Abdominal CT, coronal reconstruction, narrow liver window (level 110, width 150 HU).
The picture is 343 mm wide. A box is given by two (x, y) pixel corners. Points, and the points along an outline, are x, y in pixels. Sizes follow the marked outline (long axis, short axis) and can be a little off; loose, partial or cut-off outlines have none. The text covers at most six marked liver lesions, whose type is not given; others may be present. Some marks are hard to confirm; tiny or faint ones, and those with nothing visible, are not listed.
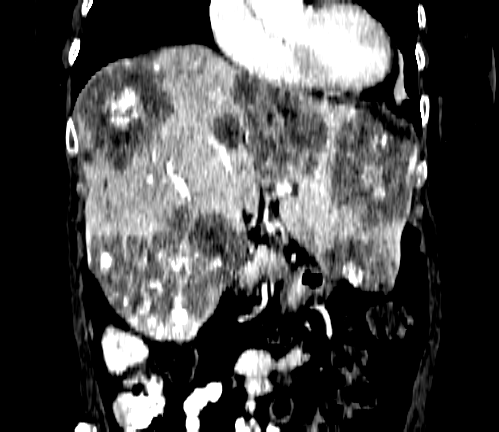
One marked liver lesion appears as at least four separate parts on this plane. (1a) Heterogeneous part, 105 x 91 mm overall, in the liver, subcapsular, within (92, 205)-(244, 344). (1b) Large lobulated hypoattenuating part, in the left liver lobe, abutting the liver capsule, at (369, 175). (1c) Lobulated hypoattenuating part in the left hepatic lobe, 87 x 63 mm overall, within (214, 74)-(328, 182). (1d) 81 x 60 mm heterogeneous part mainly in the right lobe, subcapsular, within (78, 61)-(173, 169). Part 1a may consist of adjoining lesions.